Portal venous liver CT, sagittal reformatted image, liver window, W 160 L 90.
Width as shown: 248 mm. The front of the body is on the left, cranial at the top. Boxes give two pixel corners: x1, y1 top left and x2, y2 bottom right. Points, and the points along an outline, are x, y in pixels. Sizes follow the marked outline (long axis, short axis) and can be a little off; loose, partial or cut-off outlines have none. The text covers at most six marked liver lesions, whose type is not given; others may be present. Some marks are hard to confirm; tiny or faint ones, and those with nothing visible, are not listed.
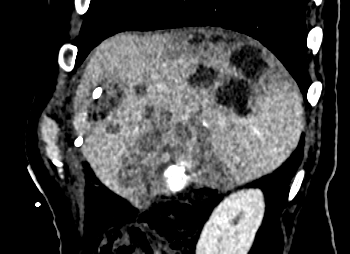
FINDINGS: This plane shows five marked areas, which belong to four liver lesions. (1) Large heterogeneous lesion in the right hepatic lobe, at (182, 147). (2) Large hypoattenuating lesion in the right lobe, abutting the liver capsule, at (233, 84). (3a) Hypoattenuating part in the right lobe, toward the front, at (109, 99). (4) Hypoattenuating lesion, 0.9 cm, in the right lobe, outline 137,85 145,86 145,91 142,95 136,94 135,87. (3b) Hypoattenuating part, 0.9 x 0.7 cm, in the right hepatic lobe, toward the front, outline 108,123 116,124 118,128 116,132 109,132 107,130. Lesion 1 is heterogeneous, ranging from about 55 to 140 HU. Its outline is notched, as when neighboring lesions touch. A markedly hyperattenuating focus of over 300 HU lies within it at (177, 171).
Summary: Multiple liver lesions in the right lobe.